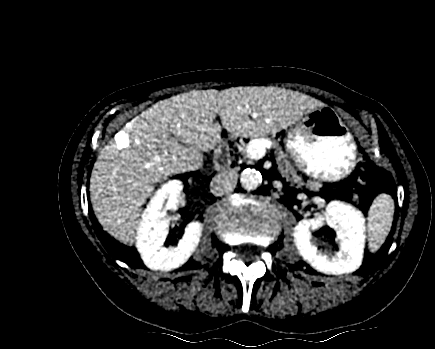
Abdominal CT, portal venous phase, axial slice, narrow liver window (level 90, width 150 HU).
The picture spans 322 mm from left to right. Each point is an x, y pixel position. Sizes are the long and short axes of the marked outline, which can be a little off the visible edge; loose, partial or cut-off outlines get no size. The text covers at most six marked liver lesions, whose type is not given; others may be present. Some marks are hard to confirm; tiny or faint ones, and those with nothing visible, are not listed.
A rounded markedly hyperattenuating focal lesion is seen in the right lobe; it measures about 1.2 x 1.1 cm on this slice. A markedly hyperattenuating focus of over 300 HU lies within it. It lies at (121, 139).